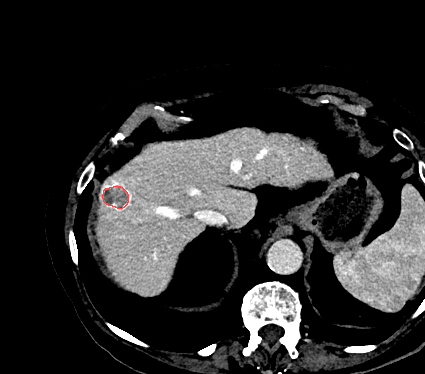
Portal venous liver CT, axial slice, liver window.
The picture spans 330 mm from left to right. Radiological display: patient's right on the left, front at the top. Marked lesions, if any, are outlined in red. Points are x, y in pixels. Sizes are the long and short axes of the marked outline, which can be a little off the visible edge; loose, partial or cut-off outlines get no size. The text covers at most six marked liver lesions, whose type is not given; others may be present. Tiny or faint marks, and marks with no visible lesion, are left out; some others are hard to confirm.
Findings: Hypoattenuating lesion in the right hepatic lobe, about 2.0 x 1.5 cm. It measures about 95 HU against about 130 HU in the liver around it.
Impression: Hypoattenuating lesion in the right hepatic lobe, up to 2.0 cm here.